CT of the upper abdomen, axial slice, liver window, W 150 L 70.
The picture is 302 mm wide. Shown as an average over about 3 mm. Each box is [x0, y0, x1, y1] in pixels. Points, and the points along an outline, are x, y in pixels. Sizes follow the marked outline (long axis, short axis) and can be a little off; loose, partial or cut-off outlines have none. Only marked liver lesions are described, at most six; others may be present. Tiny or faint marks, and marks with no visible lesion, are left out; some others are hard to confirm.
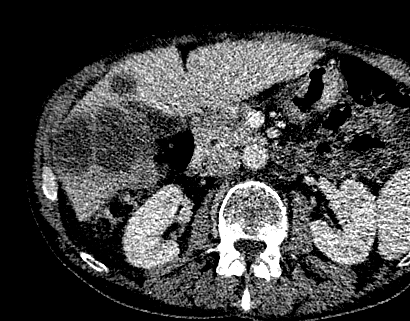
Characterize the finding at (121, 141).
Large hypoattenuating lesion in the right hepatic lobe. It is hypoattenuating to the liver parenchyma by about 40 HU (35 versus 75 HU).
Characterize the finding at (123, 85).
Hypoattenuating lesion in the right hepatic lobe, anteriorly, about 2.1 x 1.8 cm. It measures about 35 HU against about 85 HU in the liver around it.